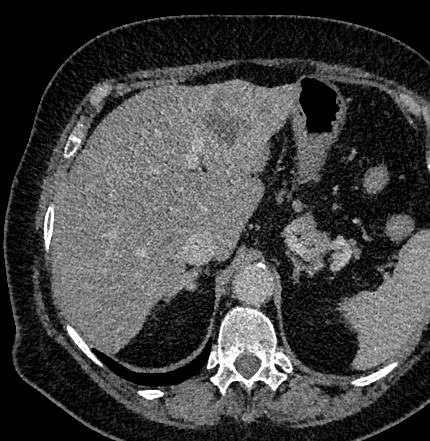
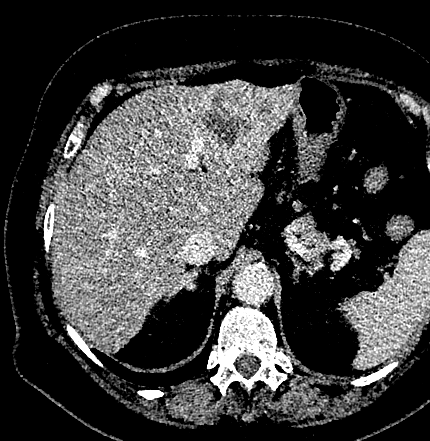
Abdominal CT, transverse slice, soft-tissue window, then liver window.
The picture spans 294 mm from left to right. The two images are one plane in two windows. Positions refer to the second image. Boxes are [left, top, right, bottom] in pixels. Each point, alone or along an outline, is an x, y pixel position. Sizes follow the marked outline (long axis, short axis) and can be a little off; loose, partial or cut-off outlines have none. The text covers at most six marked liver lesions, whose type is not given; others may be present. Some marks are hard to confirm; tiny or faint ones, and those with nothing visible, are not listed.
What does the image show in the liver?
This slice shows a lobulated hypoattenuating lesion in the left lobe. It is larger on the slices below.
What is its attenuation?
Its attenuation is about 35 HU; the adjacent liver is about 75 HU. Its outline is notched, as when neighboring lesions touch.
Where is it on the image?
Location on the image: (220, 123).